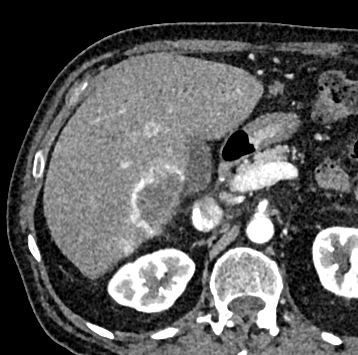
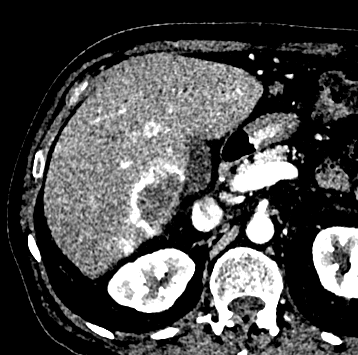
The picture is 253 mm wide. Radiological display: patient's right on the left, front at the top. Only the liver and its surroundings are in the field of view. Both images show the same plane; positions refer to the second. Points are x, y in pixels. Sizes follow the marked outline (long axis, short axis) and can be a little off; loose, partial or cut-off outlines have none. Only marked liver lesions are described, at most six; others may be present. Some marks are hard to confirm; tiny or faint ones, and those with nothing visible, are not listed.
CT of the upper abdomen, transverse slice, shown in an abdominal window and a narrow liver window.
FINDINGS: This slice shows two marked liver lesions. (1) Hypoattenuating lesion mostly in the right hepatic lobe, at (154, 201). This slice passes near its lower end. (2) Hyperattenuating focal lesion in the liver, at (153, 129).
Conclusion: Two liver lesions on this slice.